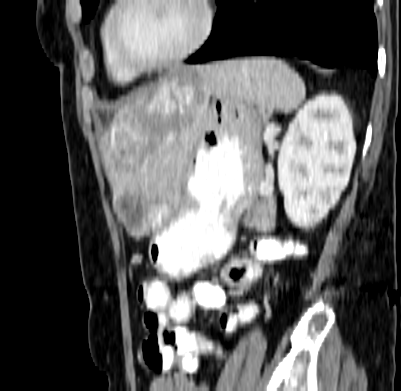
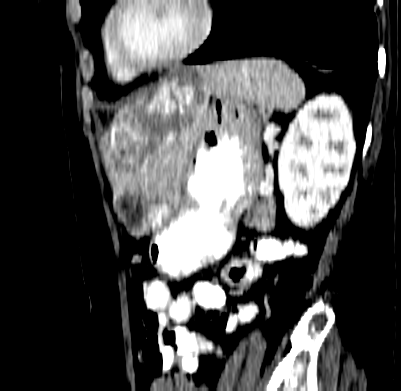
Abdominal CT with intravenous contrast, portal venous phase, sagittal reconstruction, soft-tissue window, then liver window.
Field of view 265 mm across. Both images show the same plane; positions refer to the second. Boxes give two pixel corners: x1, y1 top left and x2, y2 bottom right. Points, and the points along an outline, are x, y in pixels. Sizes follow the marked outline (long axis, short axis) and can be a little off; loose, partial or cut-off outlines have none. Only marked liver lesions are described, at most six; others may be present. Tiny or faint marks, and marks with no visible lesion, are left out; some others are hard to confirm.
This plane shows two marked liver lesions. (1) Large lesion with heterogeneous enhancement, in the left liver lobe, at (169, 106). (2) Heterogeneously enhancing lesion, in the left liver lobe, at (143, 213). Lesion 1's values run from about 80 to 165 HU.